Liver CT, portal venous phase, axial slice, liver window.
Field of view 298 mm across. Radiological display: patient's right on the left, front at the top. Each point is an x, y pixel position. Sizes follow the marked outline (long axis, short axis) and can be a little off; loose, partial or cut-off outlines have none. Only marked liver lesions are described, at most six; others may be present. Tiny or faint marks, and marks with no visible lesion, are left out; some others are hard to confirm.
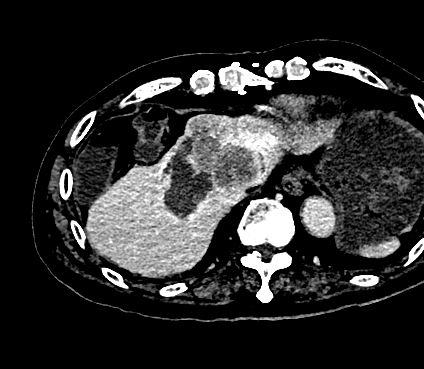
- Findings: There is a large hypoattenuating mass lesion in the liver.
- Appearance: It is hypoattenuating to the liver parenchyma by about 50 HU (65 versus 115 HU). It enhances only in part, measuring from about 25 to 130 HU.
- Position: (206, 158).
- Impression: Large hypoattenuating mass lesion in the liver.